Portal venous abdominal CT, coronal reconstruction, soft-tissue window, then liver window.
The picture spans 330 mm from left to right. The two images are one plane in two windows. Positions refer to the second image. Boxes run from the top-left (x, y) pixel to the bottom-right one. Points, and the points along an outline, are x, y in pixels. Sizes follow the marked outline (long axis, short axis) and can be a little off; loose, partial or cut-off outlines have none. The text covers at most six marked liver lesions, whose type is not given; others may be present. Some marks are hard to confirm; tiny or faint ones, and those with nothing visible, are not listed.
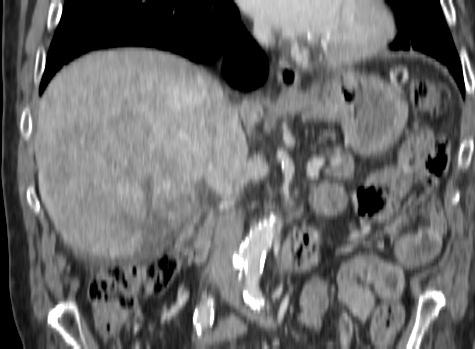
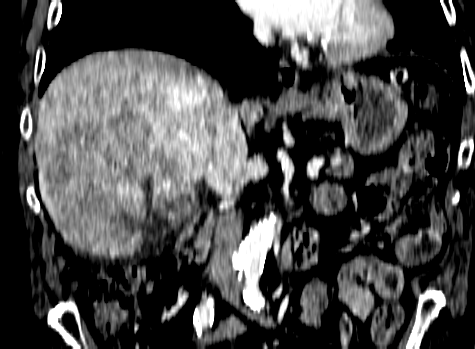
This plane shows two marked liver lesions. (1) Large hypoattenuating lesion, in the right hepatic lobe, at (112, 195). (2) Hypoattenuating focal lesion, in the liver, at (190, 72). Lesion 1 measures about 85 HU against about 105 HU in the liver around it. It enhances only in part, measuring from about 35 to 105 HU.